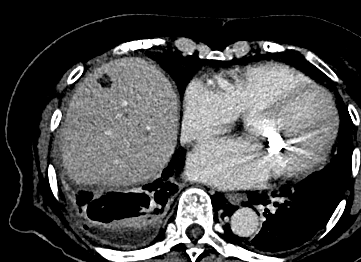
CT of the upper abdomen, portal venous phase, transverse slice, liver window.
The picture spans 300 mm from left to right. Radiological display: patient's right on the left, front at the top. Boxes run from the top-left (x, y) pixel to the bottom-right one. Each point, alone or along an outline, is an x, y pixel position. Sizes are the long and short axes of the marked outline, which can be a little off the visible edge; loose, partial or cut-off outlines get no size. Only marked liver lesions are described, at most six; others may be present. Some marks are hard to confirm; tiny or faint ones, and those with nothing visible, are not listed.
This slice shows a rounded hypoattenuating lesion in the liver, about 12 by 11 mm. Its attenuation is about 15 HU; the adjacent liver is about 85 HU. Its margin is well defined. Its outline runs through 104,74 107,75 111,81 109,86 102,86 98,81 98,79.